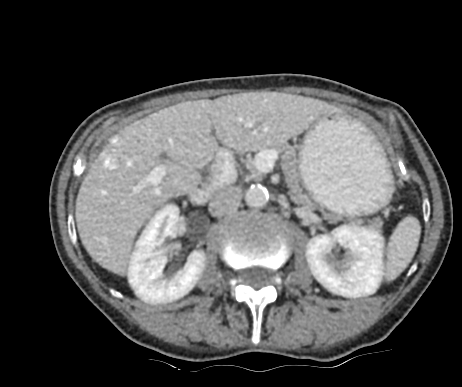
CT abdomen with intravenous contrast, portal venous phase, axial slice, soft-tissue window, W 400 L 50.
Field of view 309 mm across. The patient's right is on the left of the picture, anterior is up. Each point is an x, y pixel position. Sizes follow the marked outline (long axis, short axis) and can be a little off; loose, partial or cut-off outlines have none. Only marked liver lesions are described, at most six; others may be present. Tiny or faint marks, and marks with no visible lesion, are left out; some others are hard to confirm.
- Findings: There is a hyperattenuating lesion in the right lobe.
- Appearance: It is hyperattenuating to the liver parenchyma by about 65 HU (190 versus 125 HU).
- Position: It lies at (107, 160).
- Impression: Hyperattenuating lesion in the right lobe.